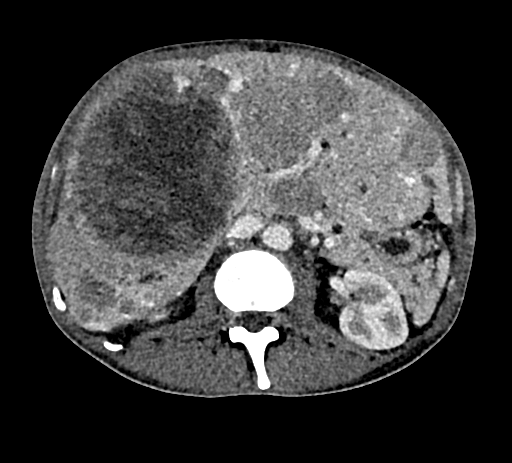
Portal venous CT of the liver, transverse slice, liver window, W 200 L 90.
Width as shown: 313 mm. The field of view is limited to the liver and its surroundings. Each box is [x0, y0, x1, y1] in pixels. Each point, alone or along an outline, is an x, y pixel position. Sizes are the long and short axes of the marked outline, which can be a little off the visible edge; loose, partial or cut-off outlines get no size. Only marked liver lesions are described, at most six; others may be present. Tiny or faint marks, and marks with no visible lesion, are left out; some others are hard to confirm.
There are seven marked areas on this slice; they are parts of four liver lesions. (1a) 12.6 x 10.1 cm hypoattenuating part in the liver, outline 139,66 150,66 162,76 169,74 183,87 195,85 209,70 221,73 226,79 217,101 231,137 229,167 235,196 223,227 175,267 116,250 98,234 80,208 74,181 85,130 128,74. (1b) Hypoattenuating part, 7.6 x 6.0 cm, in the left hepatic lobe, outline 260,72 278,73 302,82 315,75 320,75 329,82 345,82 356,92 357,98 352,106 341,115 336,123 327,127 311,139 306,153 297,162 291,165 270,164 257,157 242,138 242,114 236,104 237,94. (2) 3.1 x 2.2 cm oval hypoattenuating lesion in the left lobe, outline 418,122 428,123 433,130 434,136 436,155 432,167 426,171 416,169 401,157 402,137 405,132. (1c) 2.9 x 2.1 cm oval hypoattenuating part in the liver, outline 294,178 308,183 314,189 316,198 312,208 286,211 279,208 272,201 270,189 273,184. (3a) 2.8 x 2.5 cm round hypoattenuating part in the right hepatic lobe, outline 85,275 90,275 106,283 114,289 117,296 116,303 104,309 95,310 86,320 82,319 79,315 80,302 77,295 77,286 81,278. (3b) Hypoattenuating part, 0.6 cm, in the right liver lobe, outline 124,303 129,303 131,308 125,310 122,306. Part 1a is hypoattenuating to the liver parenchyma by about 50 HU (45 versus 95 HU). It is partially enhancing, ranging from about 20 to 75 HU.